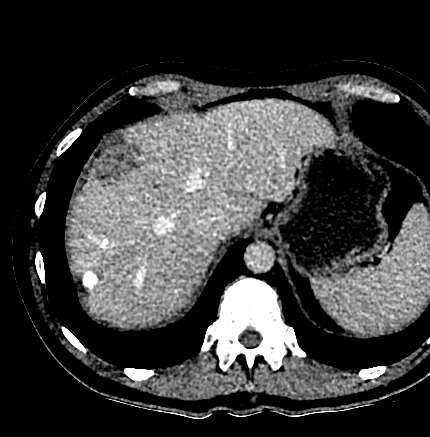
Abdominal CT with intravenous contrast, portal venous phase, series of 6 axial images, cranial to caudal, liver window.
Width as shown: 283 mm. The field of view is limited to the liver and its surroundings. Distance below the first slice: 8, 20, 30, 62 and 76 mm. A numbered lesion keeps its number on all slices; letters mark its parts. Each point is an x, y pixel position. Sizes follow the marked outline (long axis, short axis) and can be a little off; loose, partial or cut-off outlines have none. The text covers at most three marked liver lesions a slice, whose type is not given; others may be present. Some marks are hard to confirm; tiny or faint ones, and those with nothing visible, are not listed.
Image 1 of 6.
This slice shows two marked liver lesions. (1) 35 x 30 mm round hypoattenuating mass lesion mostly in the right hepatic lobe, subcapsular, at (116, 159). (2) Markedly hyperattenuating lesion, 8 mm, in the right liver lobe, at (89, 279). Lesion 1 is hypoattenuating to the liver parenchyma by about 30 HU (70 versus 100 HU).
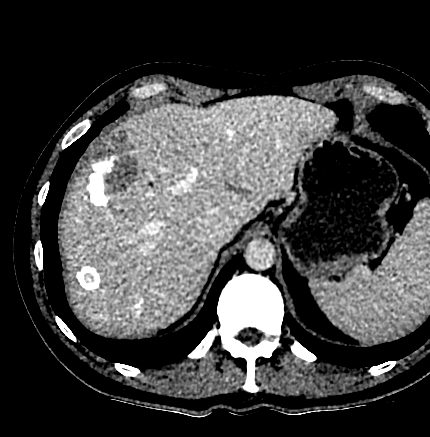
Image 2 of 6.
Two focal liver lesions are marked on this slice. (1) 51 x 34 mm heterogeneous mass lesion mainly in the right lobe, at (115, 166). (2) 14 x 12 mm round hyperattenuating lesion in the right lobe, at (88, 279). Lesion 1 contains markedly hyperattenuating material (over 500 HU).
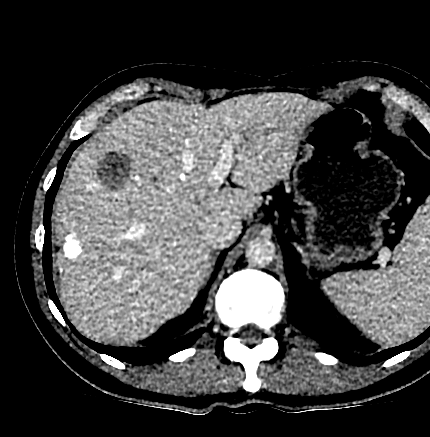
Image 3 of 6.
Two focal liver lesions are marked on this slice. (1) 26 x 24 mm rounded hypoattenuating, poorly enhancing lesion in the right liver lobe, at (114, 168). (3) Markedly hyperattenuating focal lesion, 14 x 13 mm, in the right lobe, at (72, 249). Lesion 1 is hypoattenuating to the liver parenchyma by about 45 HU (55 versus 100 HU).
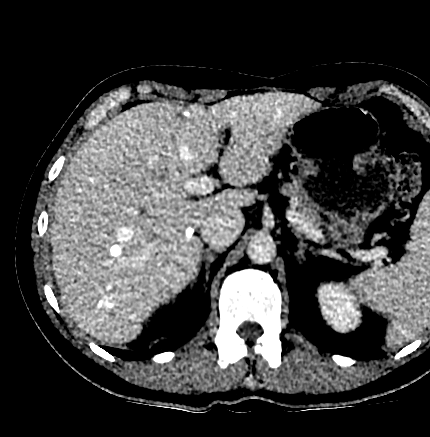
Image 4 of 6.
(4) There is a hypoattenuating focal lesion in the liver, measuring about 3 mm. It is too small to characterize. Location on the image: (179, 114).
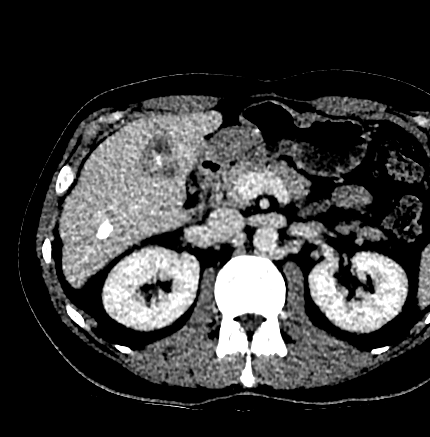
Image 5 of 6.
Two focal liver lesions are marked on this slice. (5) Rounded hypoattenuating lesion, 30 x 26 mm, in the liver, at (156, 158). (6) Markedly hyperattenuating focal lesion, 10 x 9 mm, in the right liver lobe, at (104, 231). Lesion 5 is hypoattenuating to the liver parenchyma by about 25 HU (75 versus 100 HU). It enhances unevenly, from about 40 to 115 HU.
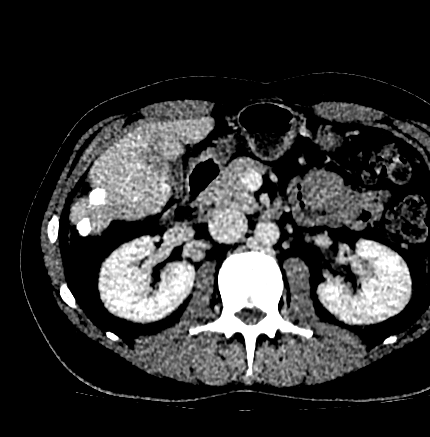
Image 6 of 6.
Three marked liver lesions are seen on this slice. (5) Rounded hypoattenuating focal lesion, 18 x 15 mm, in the liver, at (154, 156). (7) 8 mm markedly hyperattenuating lesion in the right lobe, at (97, 196). (8) Markedly hyperattenuating lesion, 6 mm, in the right hepatic lobe, at (84, 227). Lesions 7 and 8 are too small to characterize. Lesion 5's attenuation is about 75 HU; the adjacent liver is about 100 HU.
Summary: These slices show eight marked liver lesions. The largest is 3.4 x 4.8 x 4.0 cm in extent (transverse x anteroposterior x craniocaudal), about 24 mL.